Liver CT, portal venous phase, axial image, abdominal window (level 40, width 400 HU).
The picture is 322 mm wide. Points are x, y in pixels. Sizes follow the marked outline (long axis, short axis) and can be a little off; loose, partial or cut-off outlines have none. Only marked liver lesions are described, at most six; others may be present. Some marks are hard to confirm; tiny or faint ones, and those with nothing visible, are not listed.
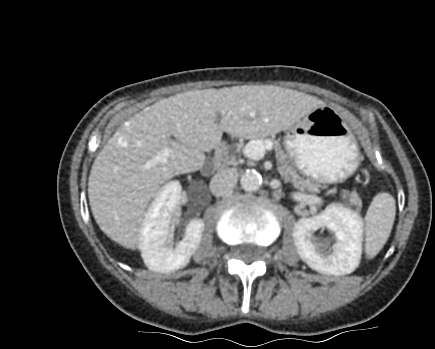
Findings: A hyperattenuating focal lesion is seen in the right hepatic lobe; it measures about 0.8 x 0.6 cm on this slice. Location on the image: (121, 140).
Impression: Hyperattenuating focal lesion in the right hepatic lobe, up to 8 mm here.